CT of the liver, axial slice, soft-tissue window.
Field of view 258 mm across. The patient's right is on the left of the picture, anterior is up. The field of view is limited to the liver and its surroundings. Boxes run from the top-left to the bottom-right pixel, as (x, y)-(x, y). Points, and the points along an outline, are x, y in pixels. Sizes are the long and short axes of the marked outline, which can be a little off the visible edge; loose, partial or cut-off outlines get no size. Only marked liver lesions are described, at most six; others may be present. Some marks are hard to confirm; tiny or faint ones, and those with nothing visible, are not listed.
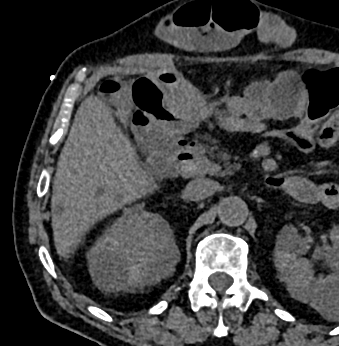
On this image: This slice shows at least two marked liver lesions. (1) Lesion, 9 mm, in the right liver lobe, within (53, 203)-(64, 214). (2) Lesion, 8 by 6 mm, in the right liver lobe, within (96, 187)-(104, 195). At this size, both are too small to characterize.
IMPRESSION: Multiple liver lesions in the right lobe, up to 9 mm here.